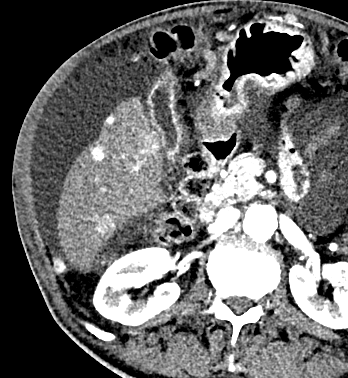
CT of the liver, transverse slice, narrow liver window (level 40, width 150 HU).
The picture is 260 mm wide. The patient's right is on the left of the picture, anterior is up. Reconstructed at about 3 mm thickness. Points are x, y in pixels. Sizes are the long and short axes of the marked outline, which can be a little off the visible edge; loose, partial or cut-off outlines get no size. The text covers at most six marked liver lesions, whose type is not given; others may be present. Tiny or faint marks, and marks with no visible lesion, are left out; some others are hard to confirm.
Three marked liver lesions are seen on this slice. (1) 1.3 x 1.2 cm rounded hyperattenuating focal lesion in the right liver lobe, at (105, 225). (2) 1.0 x 0.9 cm hyperattenuating lesion in the right lobe, anteriorly, at (110, 120). (3) Oval hyperattenuating lesion, 1.1 x 0.8 cm, in the right liver lobe, at (98, 156). Lesion 1 is hyperattenuating to the liver parenchyma by about 25 HU (75 versus 50 HU).